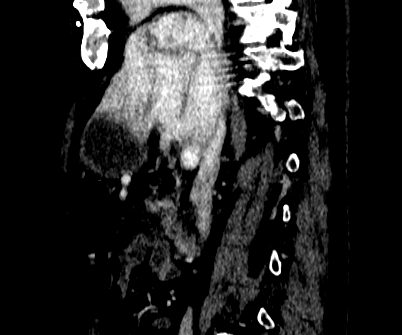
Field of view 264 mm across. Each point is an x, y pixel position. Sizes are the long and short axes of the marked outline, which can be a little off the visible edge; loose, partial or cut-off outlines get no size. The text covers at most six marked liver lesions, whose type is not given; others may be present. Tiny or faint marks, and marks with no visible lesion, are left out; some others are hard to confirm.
Portal venous liver CT, sagittal reformat, narrow liver window (level 120, width 200 HU).
Findings: There is a large hyperattenuating lesion in the liver. It is hyperattenuating to the liver parenchyma by about 30 HU (170 versus 140 HU). It enhances unevenly, from about 125 to 200 HU. It could be a cluster of lesions or two adjacent lesions that have merged. Location on the image: (176, 78).
Summary: Large hyperattenuating lesion in the liver.